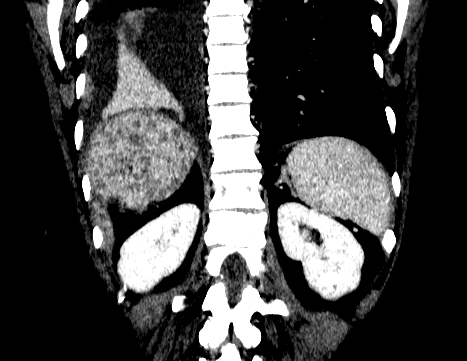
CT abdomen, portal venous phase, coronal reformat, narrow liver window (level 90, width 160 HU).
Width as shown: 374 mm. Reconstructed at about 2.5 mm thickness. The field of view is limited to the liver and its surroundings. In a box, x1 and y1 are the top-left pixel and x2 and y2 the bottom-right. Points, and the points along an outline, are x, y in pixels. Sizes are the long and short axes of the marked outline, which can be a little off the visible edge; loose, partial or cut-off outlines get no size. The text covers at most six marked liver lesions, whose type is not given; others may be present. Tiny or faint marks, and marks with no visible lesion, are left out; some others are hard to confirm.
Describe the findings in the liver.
Large heterogeneously enhancing lesion in the right hepatic lobe.
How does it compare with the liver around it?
It ranges from about 70 to 125 HU.
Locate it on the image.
Position: (141, 146).